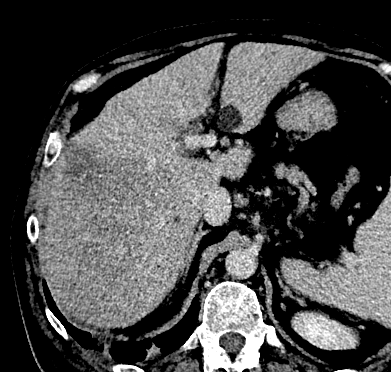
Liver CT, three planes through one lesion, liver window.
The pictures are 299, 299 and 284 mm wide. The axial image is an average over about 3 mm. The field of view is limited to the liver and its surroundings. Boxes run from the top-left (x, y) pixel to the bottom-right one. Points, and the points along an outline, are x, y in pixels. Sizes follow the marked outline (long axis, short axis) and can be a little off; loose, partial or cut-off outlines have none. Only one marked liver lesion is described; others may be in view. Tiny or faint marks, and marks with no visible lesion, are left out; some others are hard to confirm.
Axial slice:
This slice shows a large slightly hypoattenuating lesion mostly in the right hepatic lobe. It is hypoattenuating to the liver parenchyma by about 15 HU (45 versus 60 HU). Location on the image: (108, 181).
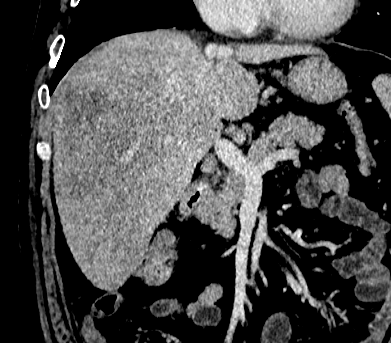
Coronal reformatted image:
Position: (97, 124).
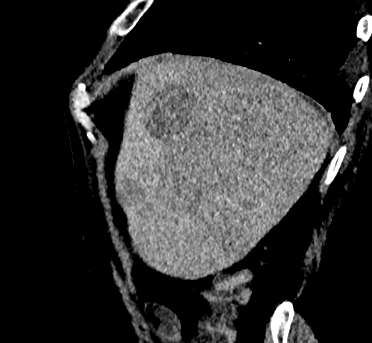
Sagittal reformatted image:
Location on the image: (171, 115).
IMPRESSION: Large slightly hypoattenuating lesion mostly in the right hepatic lobe.